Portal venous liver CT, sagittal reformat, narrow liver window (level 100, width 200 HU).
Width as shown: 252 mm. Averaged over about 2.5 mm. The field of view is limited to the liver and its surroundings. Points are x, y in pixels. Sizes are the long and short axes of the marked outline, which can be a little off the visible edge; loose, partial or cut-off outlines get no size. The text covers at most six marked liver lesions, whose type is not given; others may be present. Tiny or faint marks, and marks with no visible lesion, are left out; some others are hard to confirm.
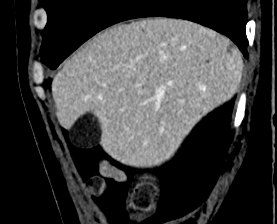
At least two marked liver lesions are seen on this plane. (1) Hypoattenuating focal lesion, 8 x 4 mm, in the right liver lobe, posteriorly, at (229, 48). (2) 4 mm hypoattenuating focal lesion in the right hepatic lobe, toward the back, at (208, 61). Both are too small to characterize.